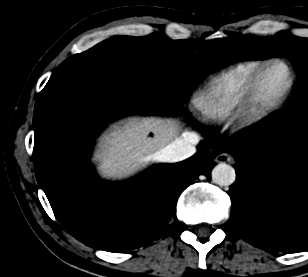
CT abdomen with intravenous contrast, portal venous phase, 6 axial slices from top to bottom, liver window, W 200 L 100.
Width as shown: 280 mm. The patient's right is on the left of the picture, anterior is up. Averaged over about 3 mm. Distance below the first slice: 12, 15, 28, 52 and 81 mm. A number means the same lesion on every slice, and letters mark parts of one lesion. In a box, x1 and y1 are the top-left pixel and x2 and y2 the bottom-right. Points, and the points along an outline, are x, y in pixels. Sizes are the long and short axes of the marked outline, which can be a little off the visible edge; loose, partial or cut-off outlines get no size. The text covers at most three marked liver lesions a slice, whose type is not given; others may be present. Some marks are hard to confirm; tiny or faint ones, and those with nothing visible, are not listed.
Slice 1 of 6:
(1) A hypoattenuating lesion is seen in the liver; it measures about 6 mm on this slice. At this size it is too small to characterize. Position: x1=148 y1=132 x2=153 y2=137.
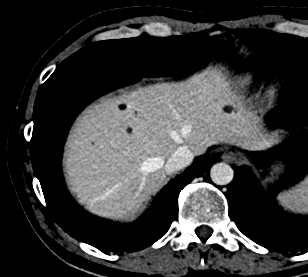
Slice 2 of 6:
This slice shows four marked liver lesions. (2) 10 x 8 mm hypoattenuating lesion in the left hepatic lobe, within x1=223 y1=105 x2=233 y2=113. (3) 7 mm hypoattenuating lesion in the liver, within x1=118 y1=103 x2=125 y2=109. (4) Hypoattenuating focal lesion, 7 mm, in the right hepatic lobe, within x1=126 y1=127 x2=132 y2=133. Lesions 3 and 4 are too small to characterize. Lesion 2 measures about 25 HU against about 115 HU in the liver around it. It is well circumscribed.
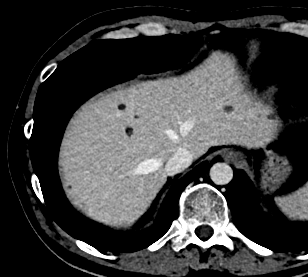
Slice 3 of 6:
Six marked liver lesions are seen on this slice. (4) 8 mm hypoattenuating lesion in the right lobe, within x1=125 y1=127 x2=132 y2=135. (2) Hypoattenuating lesion, 8 mm, in the left lobe, within x1=224 y1=106 x2=232 y2=112. (3) 7 mm hypoattenuating lesion in the liver, within x1=118 y1=104 x2=124 y2=109. Lesions 4 and 3 are too small to characterize.
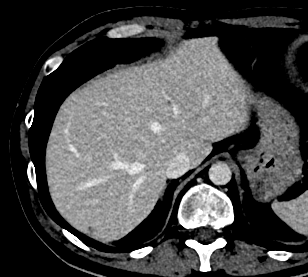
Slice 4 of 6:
(5) This slice shows a hypoattenuating lesion in the right hepatic lobe, toward the back, about 4 mm. It is too small to characterize. Position: x1=89 y1=227 x2=91 y2=231.
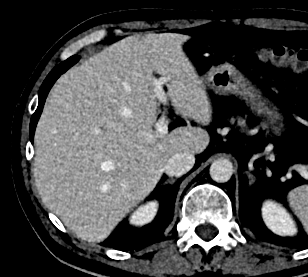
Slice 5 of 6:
No marked lesion here. Liver attenuation is about 120 HU.
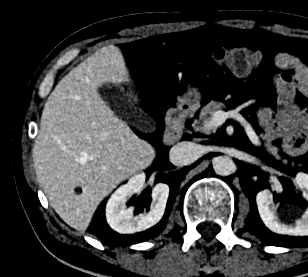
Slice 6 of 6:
(6) This slice shows a hypoattenuating lesion in the right lobe, posteriorly, about 8 mm. It is too small to characterize. Location on the image: x1=74 y1=186 x2=81 y2=194.
Conclusion: The scan holds more than 15 marked liver lesions in both lobes. The largest has a longest axial diameter of 10 mm over all slices, spans 11 mm from top to bottom and holds about 0.49 mL.